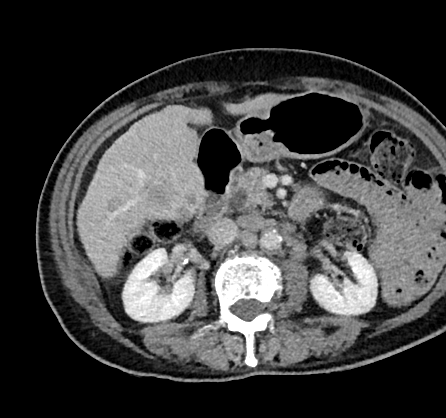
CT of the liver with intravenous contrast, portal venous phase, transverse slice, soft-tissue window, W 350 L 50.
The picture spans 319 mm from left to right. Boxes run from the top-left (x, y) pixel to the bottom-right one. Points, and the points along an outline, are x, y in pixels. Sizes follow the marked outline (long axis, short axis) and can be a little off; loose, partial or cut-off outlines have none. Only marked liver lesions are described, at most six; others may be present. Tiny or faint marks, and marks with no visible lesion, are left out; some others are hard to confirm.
{"findings": "This slice shows four marked liver lesions. (1) Hypoattenuating lesion, 22 by 20 mm, mainly in the right lobe, within (145, 182) to (174, 207). (2) 12 by 9 mm ovoid hypoattenuating lesion in the right liver lobe, within (107, 197) to (122, 210). (3) Hypoattenuating focal lesion, 8 mm, in the right lobe, within (178, 208) to (187, 217). (4) 8 mm hypoattenuating lesion in the liver, within (186, 195) to (195, 203). At this size, lesion 4 is too small to characterize.", "appearance": "Lesion 1's attenuation is about 85 HU; the adjacent liver is about 110 HU.", "impression": "Four liver lesions, the largest 2.2 cm on this slice. All are hypoattenuating to the liver."}